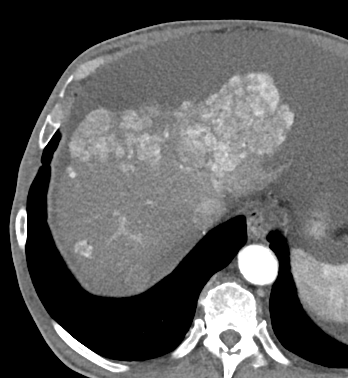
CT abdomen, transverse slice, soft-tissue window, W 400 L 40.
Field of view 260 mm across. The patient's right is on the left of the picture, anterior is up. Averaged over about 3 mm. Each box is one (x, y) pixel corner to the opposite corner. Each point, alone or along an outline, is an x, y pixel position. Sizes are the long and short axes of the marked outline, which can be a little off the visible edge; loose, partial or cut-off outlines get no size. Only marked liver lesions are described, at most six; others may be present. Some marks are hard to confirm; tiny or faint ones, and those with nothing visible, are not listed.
This slice shows at least three marked liver lesions. (1) Hyperattenuating lesion, 172 by 83 mm overall, in the liver, outline 252,73 271,76 280,98 294,113 292,127 277,147 285,156 285,164 276,175 260,183 244,189 214,189 178,166 145,163 129,172 117,172 106,165 77,161 68,153 69,140 96,110 203,101 232,77. (2) Hyperattenuating lesion, 16 by 13 mm, in the right hepatic lobe, outline 78,240 84,240 87,245 92,249 92,253 90,256 80,257 73,252 73,244. (3) 10 by 9 mm rounded hyperattenuating lesion in the right hepatic lobe, outline 67,168 73,168 76,171 76,175 74,178 68,179 65,176 65,170. Lesion 1 measures about 80 HU against about 25 HU in the liver around it. Its attenuation is heterogeneous, from about 35 to 135 HU. It may consist of adjoining lesions.